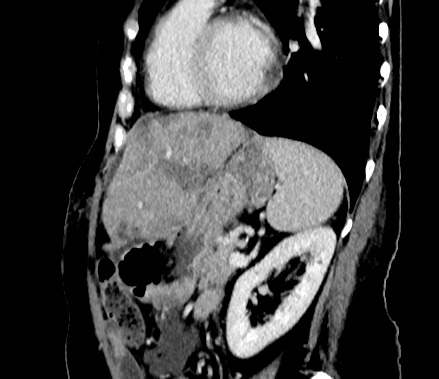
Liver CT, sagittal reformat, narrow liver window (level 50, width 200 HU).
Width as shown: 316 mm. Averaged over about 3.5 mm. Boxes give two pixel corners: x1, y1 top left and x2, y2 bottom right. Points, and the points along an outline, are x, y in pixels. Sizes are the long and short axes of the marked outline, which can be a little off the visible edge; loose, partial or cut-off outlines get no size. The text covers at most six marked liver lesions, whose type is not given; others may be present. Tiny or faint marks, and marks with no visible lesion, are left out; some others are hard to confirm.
There are at least three marked areas on this plane; they are parts of at least two liver lesions. (1a) Hypoattenuating part, in the left liver lobe, at (190, 174). (2) 1.8 x 1.4 cm hypoattenuating focal lesion in the left liver lobe, within x1=117 y1=222 x2=140 y2=240. (1b) Hypoattenuating part in the left liver lobe, at (203, 129). Part 1a is hypoattenuating to the liver parenchyma by about 20 HU (45 versus 65 HU).